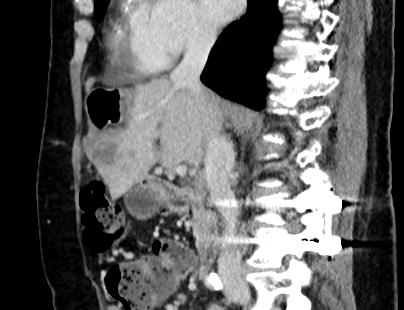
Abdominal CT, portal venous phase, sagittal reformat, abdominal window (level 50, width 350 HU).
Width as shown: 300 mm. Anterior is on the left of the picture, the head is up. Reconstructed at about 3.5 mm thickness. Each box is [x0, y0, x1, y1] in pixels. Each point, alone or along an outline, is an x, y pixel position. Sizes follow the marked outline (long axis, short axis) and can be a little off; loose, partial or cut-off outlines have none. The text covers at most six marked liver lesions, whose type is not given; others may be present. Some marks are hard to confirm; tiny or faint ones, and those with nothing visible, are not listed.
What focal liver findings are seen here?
There is a poorly enhancing, hypoattenuating lesion in the left lobe.
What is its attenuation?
Its attenuation is about 50 HU; the adjacent liver is about 100 HU.
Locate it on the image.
It lies at (105, 151).